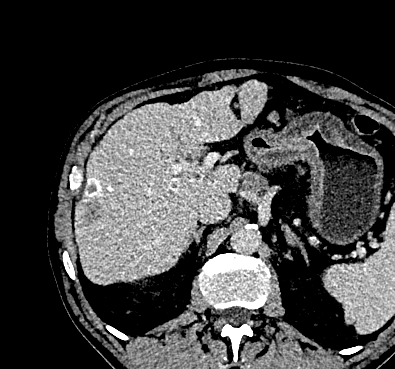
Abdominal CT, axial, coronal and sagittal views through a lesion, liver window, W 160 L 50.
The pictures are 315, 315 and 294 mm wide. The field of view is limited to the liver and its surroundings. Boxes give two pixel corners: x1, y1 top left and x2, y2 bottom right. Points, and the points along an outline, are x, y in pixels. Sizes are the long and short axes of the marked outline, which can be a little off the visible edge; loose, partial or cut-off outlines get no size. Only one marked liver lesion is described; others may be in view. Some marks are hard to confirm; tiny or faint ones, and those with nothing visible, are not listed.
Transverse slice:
Round hypoattenuating focal lesion in the right lobe, about 18 by 16 mm. Its attenuation is about 55 HU; the adjacent liver is about 80 HU. Outline: 87,202 96,203 101,211 100,216 89,223 86,222 81,216 83,206.
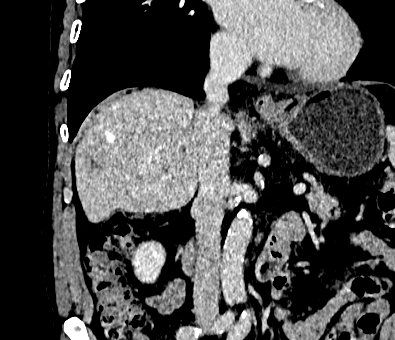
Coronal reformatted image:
Position: (91, 162).
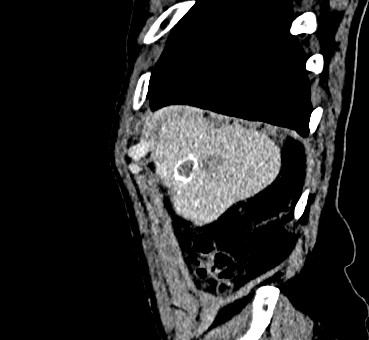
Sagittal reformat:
18 by 15 mm. Its edge follows 208,154 218,154 222,158 221,165 215,171 212,172 206,171 202,166 202,159.
Conclusion: Round hypoattenuating focal lesion in the right lobe.